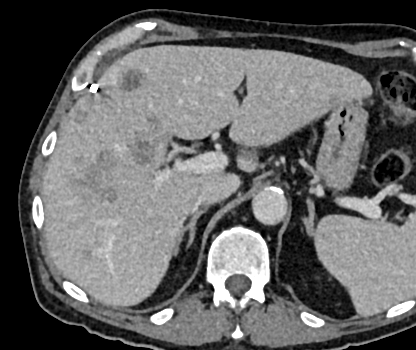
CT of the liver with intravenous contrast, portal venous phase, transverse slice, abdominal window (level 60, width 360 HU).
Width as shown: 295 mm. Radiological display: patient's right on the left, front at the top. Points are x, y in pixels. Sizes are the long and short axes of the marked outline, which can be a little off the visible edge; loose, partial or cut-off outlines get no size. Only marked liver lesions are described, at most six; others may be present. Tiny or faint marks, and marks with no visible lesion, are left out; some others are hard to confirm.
On this image: There are at least five marked areas on this slice; they are parts of at least four liver lesions. (1a) Hypoattenuating part in the right hepatic lobe, at (94, 178). This slice passes near its upper end. (1b) Hypoattenuating part, in the liver, at (142, 150). It is larger on the slices below. (2) Hypoattenuating lesion, 19 by 15 mm, in the liver, at (132, 79). (3) Hypoattenuating lesion in the left liver lobe, at (336, 103). (4) Hypoattenuating lesion, in the right hepatic lobe, toward the front, at (80, 115). It is larger on the slices above. Part 1a's attenuation is about 80 HU; the adjacent liver is about 105 HU. It may consist of adjoining lesions.
IMPRESSION: Multiple liver lesions in both lobes. All are hypoattenuating to the liver.